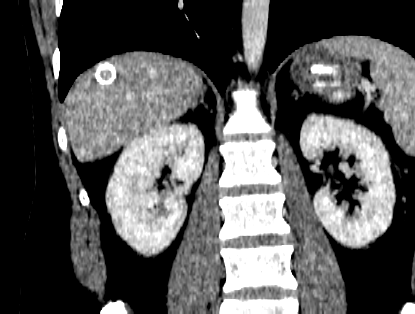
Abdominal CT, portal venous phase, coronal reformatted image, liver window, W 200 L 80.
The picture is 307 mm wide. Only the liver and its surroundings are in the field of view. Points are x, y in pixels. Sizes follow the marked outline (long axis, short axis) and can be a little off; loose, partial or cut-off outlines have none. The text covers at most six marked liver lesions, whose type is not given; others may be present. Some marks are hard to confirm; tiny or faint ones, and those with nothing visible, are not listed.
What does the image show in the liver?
This plane shows a round hyperattenuating focal lesion in the right hepatic lobe, subcapsular, about 17 by 15 mm.
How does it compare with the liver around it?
Its attenuation is about 165 HU; the adjacent liver is about 90 HU. A markedly hyperattenuating focus of over 300 HU lies within it.